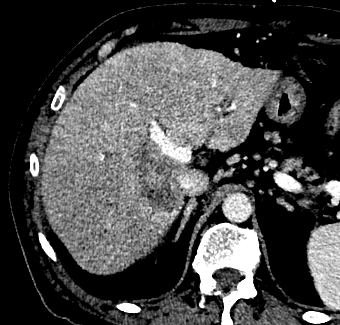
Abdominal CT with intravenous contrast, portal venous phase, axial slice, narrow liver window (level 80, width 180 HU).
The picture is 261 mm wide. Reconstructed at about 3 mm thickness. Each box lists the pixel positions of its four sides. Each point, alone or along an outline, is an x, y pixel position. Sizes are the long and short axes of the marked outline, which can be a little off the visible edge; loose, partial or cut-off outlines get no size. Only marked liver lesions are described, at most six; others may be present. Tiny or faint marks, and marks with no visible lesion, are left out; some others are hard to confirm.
FINDINGS: One marked liver lesion appears as two separate parts on this slice. (1a) Hypoattenuating part, 5.6 x 3.3 cm, mostly in the right hepatic lobe, outline (144, 143) (151, 145) (161, 155) (170, 159) (175, 165) (174, 186) (178, 192) (179, 197) (176, 206) (170, 211) (154, 209) (146, 203) (137, 199) (136, 180) (133, 173) (133, 156) (135, 151). (1b) Faintly hypoattenuating part in the left hepatic lobe, at (233, 133). Part 1a's attenuation is about 65 HU; the adjacent liver is about 90 HU.